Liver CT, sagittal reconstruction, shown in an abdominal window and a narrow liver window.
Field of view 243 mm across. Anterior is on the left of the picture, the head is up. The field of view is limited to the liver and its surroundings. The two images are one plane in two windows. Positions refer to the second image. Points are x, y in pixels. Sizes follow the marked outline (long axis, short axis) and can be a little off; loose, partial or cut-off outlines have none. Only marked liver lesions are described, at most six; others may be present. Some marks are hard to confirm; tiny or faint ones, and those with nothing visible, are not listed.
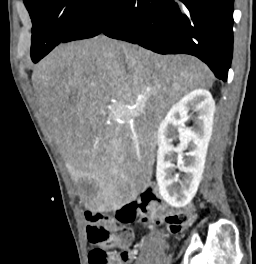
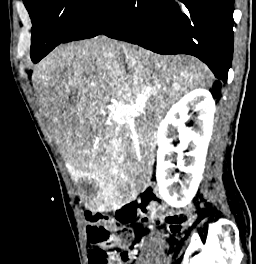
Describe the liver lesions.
A hypoattenuating focal lesion is seen in the liver; it measures about 2.5 x 2.2 cm on this plane.
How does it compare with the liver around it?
It is hypoattenuating to the liver parenchyma by about 35 HU (65 versus 100 HU).